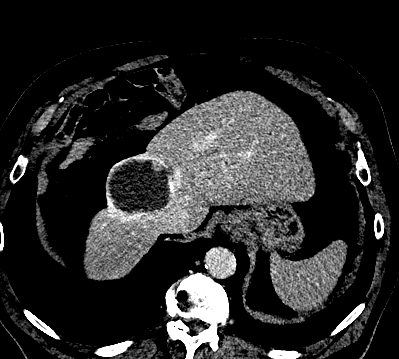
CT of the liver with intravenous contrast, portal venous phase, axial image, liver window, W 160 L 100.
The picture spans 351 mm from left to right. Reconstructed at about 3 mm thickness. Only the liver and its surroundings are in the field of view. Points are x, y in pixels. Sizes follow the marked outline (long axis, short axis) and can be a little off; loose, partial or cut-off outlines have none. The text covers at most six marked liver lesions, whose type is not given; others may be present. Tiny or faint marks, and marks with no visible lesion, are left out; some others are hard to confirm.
{"findings": "A hypoattenuating mass lesion is seen in the liver; it measures about 5.8 x 4.8 cm on this slice.", "appearance": "It measures about 40 HU against about 125 HU in the liver around it. It is well defined.", "impression": "Hypoattenuating mass lesion in the liver, up to 5.8 cm here."}